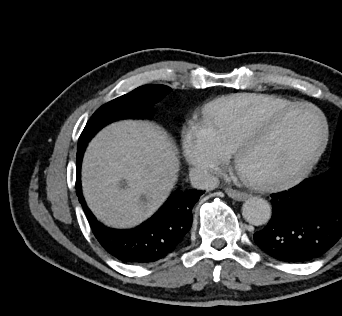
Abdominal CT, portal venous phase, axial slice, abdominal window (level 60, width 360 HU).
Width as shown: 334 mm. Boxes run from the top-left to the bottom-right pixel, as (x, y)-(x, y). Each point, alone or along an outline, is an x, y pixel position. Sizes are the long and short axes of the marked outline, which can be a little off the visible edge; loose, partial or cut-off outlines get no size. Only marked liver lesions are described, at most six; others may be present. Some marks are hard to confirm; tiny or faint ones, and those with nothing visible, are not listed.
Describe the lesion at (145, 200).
Poorly enhancing, hypoattenuating lesion in the right hepatic lobe. Its attenuation is about 50 HU; the adjacent liver is about 85 HU.
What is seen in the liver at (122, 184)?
Rounded hypoattenuating lesion in the right hepatic lobe, about 1.2 x 1.2 cm. Its attenuation is about 35 HU; the adjacent liver is about 85 HU.